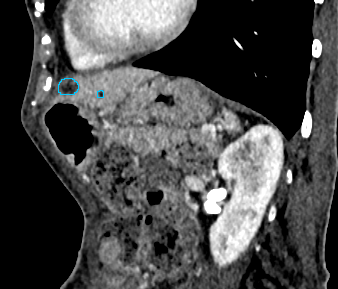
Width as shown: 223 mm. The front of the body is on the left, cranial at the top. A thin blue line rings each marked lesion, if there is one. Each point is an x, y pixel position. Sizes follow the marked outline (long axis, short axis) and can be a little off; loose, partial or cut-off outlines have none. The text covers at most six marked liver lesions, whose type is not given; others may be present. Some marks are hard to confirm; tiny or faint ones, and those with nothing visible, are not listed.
Portal venous CT of the liver, sagittal reformat, narrow liver window (level 100, width 200 HU).
Findings: Two focal liver lesions are marked on this plane. (1) Hypoattenuating lesion, 1.3 x 1.0 cm, in the left lobe, at (68, 86). (2) 0.4 cm hypoattenuating focal lesion in the left hepatic lobe, at (100, 94). At this size, lesion 2 is too small to characterize. Lesion 1 measures about 40 HU against about 115 HU in the liver around it.
Summary: Multiple liver lesions in the left lobe, up to 1.3 cm here.